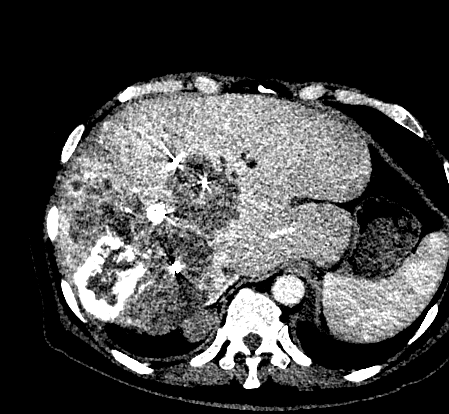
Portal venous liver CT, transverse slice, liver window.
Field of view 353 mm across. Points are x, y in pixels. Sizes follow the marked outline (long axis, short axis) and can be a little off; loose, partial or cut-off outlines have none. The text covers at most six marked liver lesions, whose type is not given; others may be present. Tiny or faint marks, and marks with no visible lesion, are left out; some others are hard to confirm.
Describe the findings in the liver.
This slice shows a large heterogeneous mass lesion mainly in the right lobe.
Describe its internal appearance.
It may consist of adjoining lesions. It contains markedly hyperattenuating material (over 500 HU).
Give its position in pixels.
Position: (133, 265).